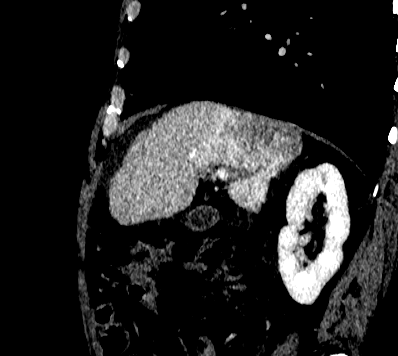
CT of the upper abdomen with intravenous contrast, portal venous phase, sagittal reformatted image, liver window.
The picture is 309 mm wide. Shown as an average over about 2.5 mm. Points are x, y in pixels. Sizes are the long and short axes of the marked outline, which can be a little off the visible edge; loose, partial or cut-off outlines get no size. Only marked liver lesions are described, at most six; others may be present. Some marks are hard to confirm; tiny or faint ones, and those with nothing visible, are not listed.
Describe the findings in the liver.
A hypoattenuating lesion is seen mainly in the right lobe, abutting the liver capsule.
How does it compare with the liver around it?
Its attenuation is about 90 HU; the adjacent liver is about 120 HU.
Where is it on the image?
Position: (254, 135).